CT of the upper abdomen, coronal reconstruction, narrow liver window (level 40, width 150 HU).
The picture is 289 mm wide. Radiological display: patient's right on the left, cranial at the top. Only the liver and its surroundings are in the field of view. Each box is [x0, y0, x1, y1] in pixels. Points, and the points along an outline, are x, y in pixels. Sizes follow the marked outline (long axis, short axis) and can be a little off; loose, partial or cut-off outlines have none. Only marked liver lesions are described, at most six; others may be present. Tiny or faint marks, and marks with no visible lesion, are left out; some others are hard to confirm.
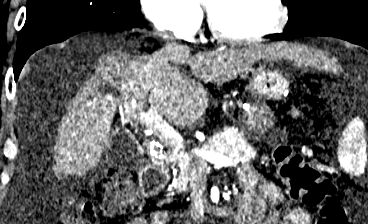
{"findings": "A lobulated hypoattenuating lesion is seen mostly in the right hepatic lobe.", "appearance": "It measures about 40 HU against about 60 HU in the liver around it. It is heterogeneous, ranging from about 5 to 70 HU. It could be a cluster of lesions or two adjacent lesions that have merged.", "position": "(103, 86).", "impression": "Lobulated hypoattenuating lesion mostly in the right hepatic lobe on this plane."}